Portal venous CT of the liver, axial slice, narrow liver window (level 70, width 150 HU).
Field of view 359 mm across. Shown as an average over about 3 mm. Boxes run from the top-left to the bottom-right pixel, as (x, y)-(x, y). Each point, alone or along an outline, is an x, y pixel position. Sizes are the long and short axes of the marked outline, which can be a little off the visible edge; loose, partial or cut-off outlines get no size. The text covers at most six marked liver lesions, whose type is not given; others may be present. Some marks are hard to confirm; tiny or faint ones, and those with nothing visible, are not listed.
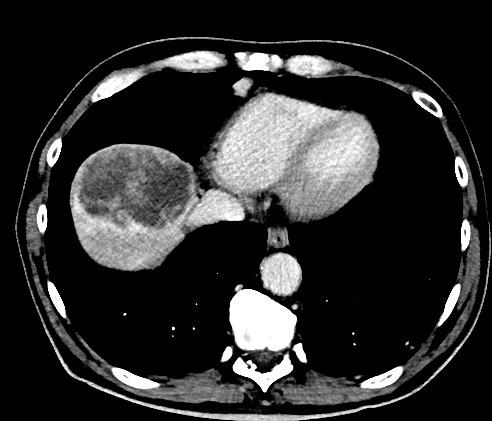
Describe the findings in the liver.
Large hypoattenuating mass lesion mainly in the right lobe, subcapsular.
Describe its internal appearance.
Its attenuation is about 50 HU; the adjacent liver is about 100 HU. It is partially enhancing, ranging from about 30 to 80 HU.
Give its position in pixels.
Location on the image: (119, 181).